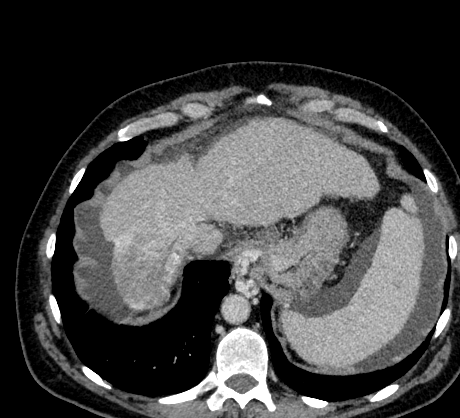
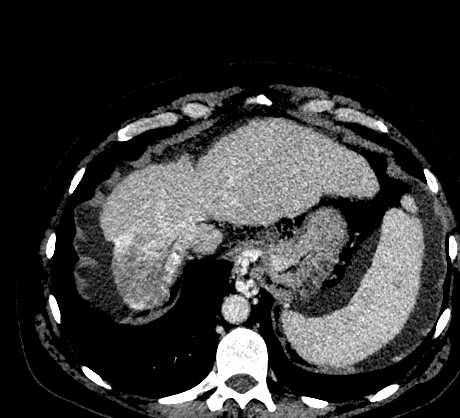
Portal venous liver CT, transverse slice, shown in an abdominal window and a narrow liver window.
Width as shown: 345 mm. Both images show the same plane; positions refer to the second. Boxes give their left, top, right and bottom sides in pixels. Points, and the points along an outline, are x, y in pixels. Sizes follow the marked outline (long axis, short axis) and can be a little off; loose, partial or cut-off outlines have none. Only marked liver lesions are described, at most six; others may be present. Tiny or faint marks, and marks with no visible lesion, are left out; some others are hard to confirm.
On this image: Hypoattenuating mass mostly in the right hepatic lobe. It measures about 85 HU against about 120 HU in the liver around it. Position: (141, 272).
IMPRESSION: Hypoattenuating mass mostly in the right hepatic lobe on this slice.